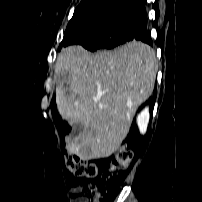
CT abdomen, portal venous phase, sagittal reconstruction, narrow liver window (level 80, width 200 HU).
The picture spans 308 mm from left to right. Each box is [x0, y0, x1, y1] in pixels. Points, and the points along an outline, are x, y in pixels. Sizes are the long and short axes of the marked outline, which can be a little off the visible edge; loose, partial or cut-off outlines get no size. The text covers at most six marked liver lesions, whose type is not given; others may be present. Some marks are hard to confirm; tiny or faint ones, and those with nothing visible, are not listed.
This plane shows two marked liver lesions. (1) Hypoattenuating mass in the right liver lobe, at (80, 131). (2) Hypoattenuating lesion in the right hepatic lobe, toward the front, 50 x 23 mm overall, outline 61,71 68,71 69,72 71,76 69,88 71,91 77,93 79,96 78,99 73,101 68,101 67,100 67,98 65,96 65,92 60,86 57,78 58,74 59,74. Lesion 1 is hypoattenuating to the liver parenchyma by about 20 HU (70 versus 90 HU). It may consist of adjoining lesions.